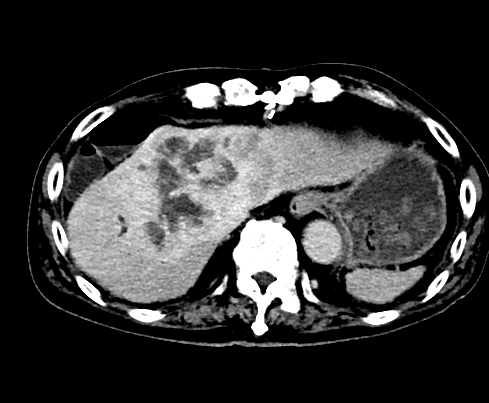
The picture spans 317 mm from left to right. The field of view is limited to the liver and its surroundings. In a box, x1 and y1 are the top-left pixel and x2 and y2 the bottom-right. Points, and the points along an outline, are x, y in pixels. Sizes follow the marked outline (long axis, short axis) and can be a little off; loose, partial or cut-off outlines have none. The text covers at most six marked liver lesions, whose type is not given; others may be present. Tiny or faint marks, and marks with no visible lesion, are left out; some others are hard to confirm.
CT of the upper abdomen, axial slice, narrow liver window (level 70, width 150 HU).
Findings: One marked liver lesion appears as two separate parts on this slice. (1a) Hypoattenuating part mostly in the right hepatic lobe, 81 by 54 mm overall, within x1=146 y1=136 x2=237 y2=249. (1b) Faintly hypoattenuating part, in the liver, at (247, 145). Part 1a measures about 65 HU against about 110 HU in the liver around it. It is heterogeneous, ranging from about 35 to 110 HU. It could be a cluster of lesions or two adjacent lesions that have merged.